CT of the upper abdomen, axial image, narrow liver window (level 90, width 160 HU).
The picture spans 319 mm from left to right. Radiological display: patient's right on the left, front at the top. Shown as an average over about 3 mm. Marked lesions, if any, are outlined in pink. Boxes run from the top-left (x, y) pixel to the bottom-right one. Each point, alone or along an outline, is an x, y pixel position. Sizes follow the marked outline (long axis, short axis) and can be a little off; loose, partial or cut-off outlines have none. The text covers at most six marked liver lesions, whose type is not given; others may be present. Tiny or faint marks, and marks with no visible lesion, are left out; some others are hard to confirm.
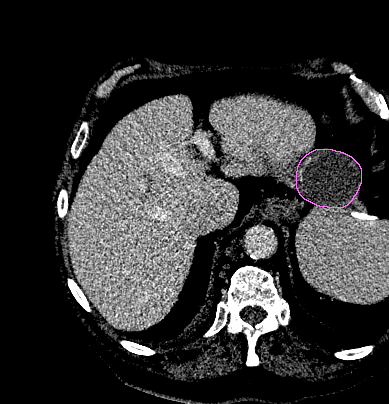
On this image: There is a round hypoattenuating mass in the left hepatic lobe, measuring about 54 x 48 mm. Its attenuation is about 45 HU; the adjacent liver is about 80 HU.
Summary: Round hypoattenuating mass, 5.4 cm, in the left hepatic lobe.